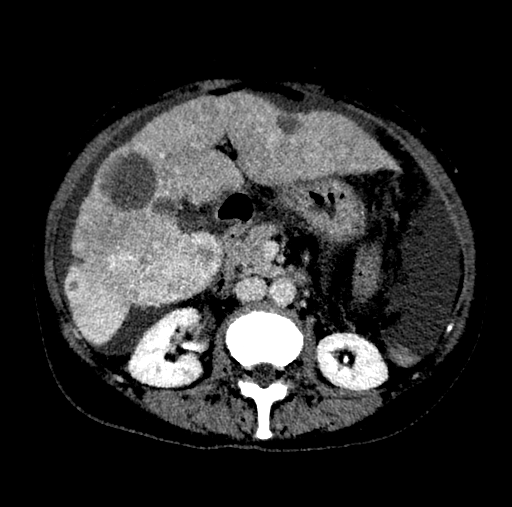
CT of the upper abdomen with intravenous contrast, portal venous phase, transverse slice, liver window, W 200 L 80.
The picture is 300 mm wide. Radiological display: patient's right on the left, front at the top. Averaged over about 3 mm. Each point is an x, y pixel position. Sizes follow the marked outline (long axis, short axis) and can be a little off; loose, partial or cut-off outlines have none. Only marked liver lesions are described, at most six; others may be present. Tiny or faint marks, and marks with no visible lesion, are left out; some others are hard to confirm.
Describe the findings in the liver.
At least four marked liver lesions are seen on this slice. (1) Rounded hypoattenuating, poorly enhancing mass lesion, 3.4 x 3.3 cm, mainly in the right lobe, at (129, 181). (2) 1.4 x 1.3 cm round hypoattenuating, poorly enhancing lesion in the left liver lobe, at (288, 122). (3) 1.2 x 0.8 cm oval hypoattenuating focal lesion in the liver, at (162, 206). (4) 0.5 cm hypoattenuating lesion in the right liver lobe, at (73, 286). Lesion 4 is too small to characterize.
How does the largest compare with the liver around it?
Lesion 1's attenuation is about 40 HU; the adjacent liver is about 95 HU.